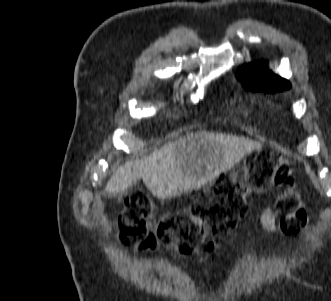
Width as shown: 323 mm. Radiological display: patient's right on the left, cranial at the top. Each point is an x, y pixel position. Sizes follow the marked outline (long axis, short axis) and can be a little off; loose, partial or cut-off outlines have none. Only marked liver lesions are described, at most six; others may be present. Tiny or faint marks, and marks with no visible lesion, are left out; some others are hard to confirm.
Portal venous CT of the liver, coronal reformatted image, soft-tissue window, W 400 L 50.
Round poorly enhancing, hypoattenuating mass in the left hepatic lobe, about 5.1 x 4.6 cm. It measures about 35 HU against about 75 HU in the liver around it.